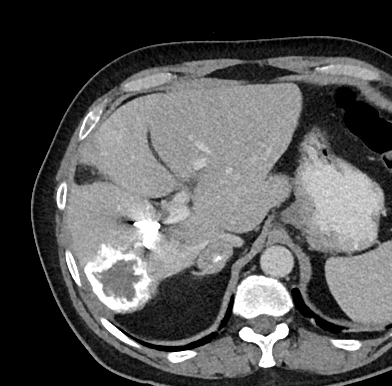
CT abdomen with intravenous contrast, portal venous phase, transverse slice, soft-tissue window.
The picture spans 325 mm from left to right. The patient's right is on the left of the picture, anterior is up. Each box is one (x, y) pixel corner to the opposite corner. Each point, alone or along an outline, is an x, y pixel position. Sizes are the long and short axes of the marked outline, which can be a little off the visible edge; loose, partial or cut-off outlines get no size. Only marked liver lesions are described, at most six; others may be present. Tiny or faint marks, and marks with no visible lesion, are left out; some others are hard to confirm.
{"findings": "This slice shows a large heterogeneous mass in the right liver lobe, subcapsular.", "appearance": "It contains markedly hyperattenuating material (over 300 HU) at (110, 302).", "position": "It lies at (119, 276).", "impression": "Large heterogeneous mass in the right liver lobe on this slice."}